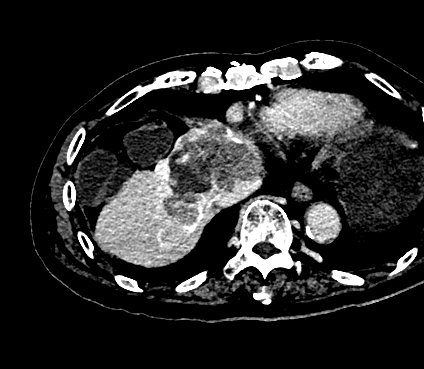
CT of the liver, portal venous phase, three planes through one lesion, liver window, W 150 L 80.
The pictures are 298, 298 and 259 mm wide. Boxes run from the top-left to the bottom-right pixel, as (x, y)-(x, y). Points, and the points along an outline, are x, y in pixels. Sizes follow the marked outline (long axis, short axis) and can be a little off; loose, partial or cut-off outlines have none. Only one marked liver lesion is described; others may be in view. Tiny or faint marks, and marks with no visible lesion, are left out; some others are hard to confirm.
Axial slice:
A large lobulated hypoattenuating lesion is seen mainly in the right lobe. It measures about 65 HU against about 110 HU in the liver around it. It is partially enhancing, ranging from about 25 to 135 HU. It may consist of adjoining lesions. It lies at (210, 157).
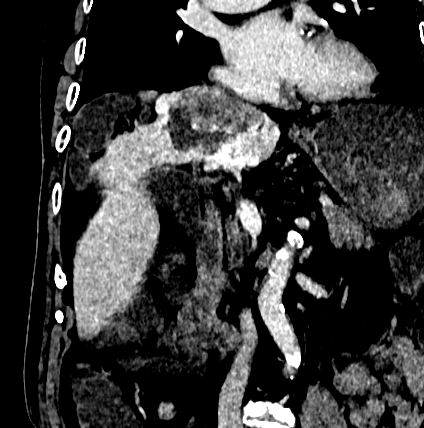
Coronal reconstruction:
Position: (210, 120).
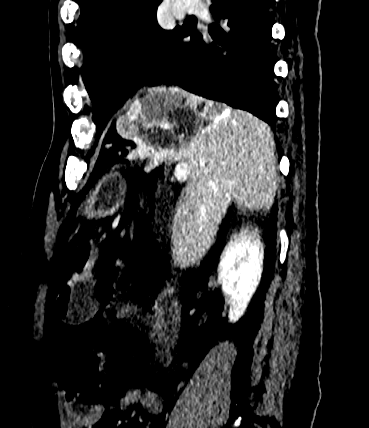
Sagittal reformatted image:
74 x 46 mm. Outline: (164, 87) (178, 88) (187, 94) (205, 94) (206, 101) (220, 102) (224, 109) (213, 116) (207, 126) (201, 128) (176, 151) (141, 148) (138, 138) (126, 136) (122, 131) (125, 111) (135, 109) (136, 97) (140, 91) (146, 88).
IMPRESSION: Large lobulated hypoattenuating lesion mainly in the right lobe.